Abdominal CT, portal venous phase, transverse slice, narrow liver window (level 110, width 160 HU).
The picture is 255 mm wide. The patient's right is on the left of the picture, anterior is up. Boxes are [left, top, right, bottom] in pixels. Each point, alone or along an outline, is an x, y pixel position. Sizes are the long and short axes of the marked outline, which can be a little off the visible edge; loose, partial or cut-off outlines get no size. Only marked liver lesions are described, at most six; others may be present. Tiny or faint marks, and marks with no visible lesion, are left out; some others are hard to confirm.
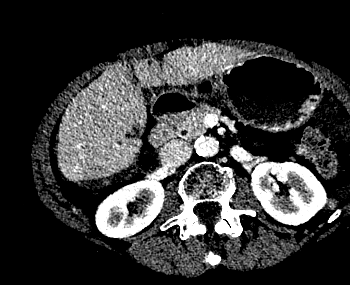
Description: Oval poorly enhancing, hypoattenuating lesion in the right hepatic lobe, about 1.2 x 0.8 cm. It measures about 55 HU against about 120 HU in the liver around it. It is well defined. It lies within [126, 125, 140, 137].
Summary: Oval poorly enhancing, hypoattenuating lesion in the right hepatic lobe, 1.2 cm on this slice.